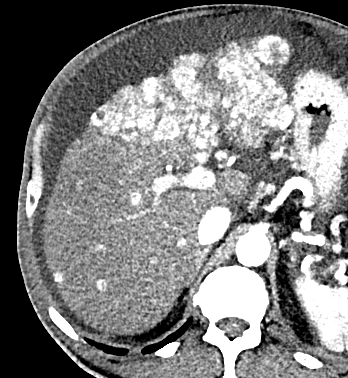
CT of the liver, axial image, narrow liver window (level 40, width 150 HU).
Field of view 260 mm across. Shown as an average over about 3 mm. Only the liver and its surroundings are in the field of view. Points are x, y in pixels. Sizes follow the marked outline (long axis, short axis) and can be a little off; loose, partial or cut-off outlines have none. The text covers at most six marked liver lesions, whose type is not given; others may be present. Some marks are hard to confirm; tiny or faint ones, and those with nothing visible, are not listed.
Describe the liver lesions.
This slice shows five marked liver lesions. (1) Large hyperattenuating mass in the liver, at (242, 94). (2) 10 x 9 mm hyperattenuating lesion in the right hepatic lobe, posteriorly, at (57, 277). (3) Hyperattenuating focal lesion, 10 x 9 mm, in the right lobe, at (134, 198). (4) Hyperattenuating lesion, 10 x 9 mm, in the right lobe, toward the back, at (101, 283). (5) 10 x 9 mm hyperattenuating lesion in the liver, at (182, 242).
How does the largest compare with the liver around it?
Lesion 1's attenuation is about 80 HU; the adjacent liver is about 30 HU. It is heterogeneous.